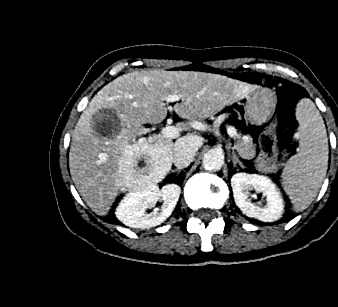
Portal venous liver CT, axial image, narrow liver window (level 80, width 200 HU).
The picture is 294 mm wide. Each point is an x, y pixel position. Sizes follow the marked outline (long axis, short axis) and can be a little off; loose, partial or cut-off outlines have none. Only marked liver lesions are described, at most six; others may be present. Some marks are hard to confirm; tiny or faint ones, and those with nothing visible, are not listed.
Findings: Two marked liver lesions are seen on this slice. (1) 4.6 x 3.6 cm mass with heterogeneous enhancement mostly in the right hepatic lobe, at (144, 165). (2) Rounded hypoattenuating, poorly enhancing lesion, 2.8 x 2.7 cm, in the right lobe, at (106, 123). Lesion 1's values run from about 75 to 145 HU.
Impression: Two liver lesions in the right lobe, the largest 4.6 cm on this slice.